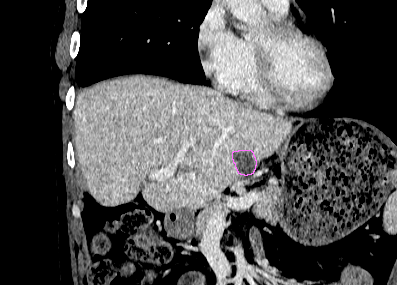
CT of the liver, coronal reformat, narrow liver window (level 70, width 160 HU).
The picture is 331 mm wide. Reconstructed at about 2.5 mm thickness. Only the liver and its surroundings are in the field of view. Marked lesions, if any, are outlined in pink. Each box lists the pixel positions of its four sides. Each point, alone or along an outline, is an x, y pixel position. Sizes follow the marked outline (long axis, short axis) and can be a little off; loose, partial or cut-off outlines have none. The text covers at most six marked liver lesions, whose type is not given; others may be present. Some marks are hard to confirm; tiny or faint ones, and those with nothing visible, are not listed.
On this image: A hypoattenuating focal lesion is seen in the liver; it measures about 23 x 18 mm on this plane. Its attenuation is about 50 HU; the adjacent liver is about 95 HU.
Summary: Hypoattenuating focal lesion in the liver, 2.3 cm on this plane.